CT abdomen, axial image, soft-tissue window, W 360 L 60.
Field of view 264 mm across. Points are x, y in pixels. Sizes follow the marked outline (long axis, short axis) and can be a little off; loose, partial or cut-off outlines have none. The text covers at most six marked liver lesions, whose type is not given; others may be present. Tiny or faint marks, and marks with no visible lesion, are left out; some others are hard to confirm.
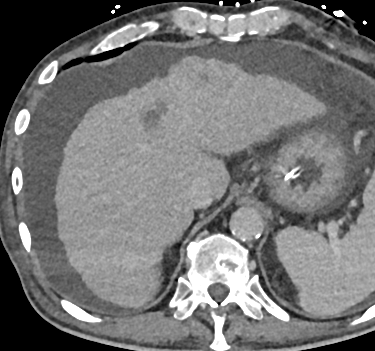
On this image: This slice shows at least two marked liver lesions. (1) Hypoattenuating focal lesion, in the liver, at (151, 118). It is larger on the slices above. (2) Hypoattenuating lesion, 0.7 x 0.5 cm, in the left hepatic lobe, at (203, 76). Lesion 2 is too small to characterize. Lesion 1 is hypoattenuating to the liver parenchyma by about 45 HU (55 versus 100 HU).
Conclusion: Multiple liver lesions.